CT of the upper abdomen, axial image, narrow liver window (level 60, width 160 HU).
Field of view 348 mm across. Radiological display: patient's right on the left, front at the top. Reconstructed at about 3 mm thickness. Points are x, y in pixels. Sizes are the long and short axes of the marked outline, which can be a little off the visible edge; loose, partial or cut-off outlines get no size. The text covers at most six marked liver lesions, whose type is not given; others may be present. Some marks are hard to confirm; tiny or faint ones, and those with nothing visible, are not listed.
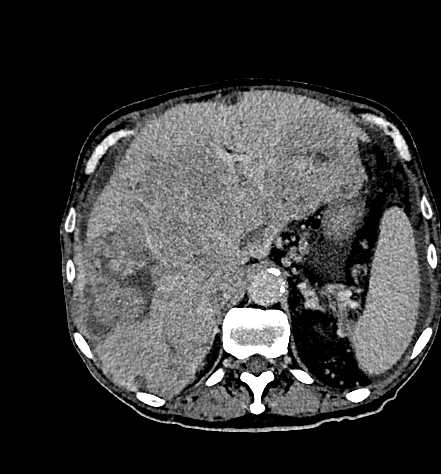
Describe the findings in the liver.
At least four marked liver lesions are seen on this slice. (1) Large heterogeneous mass, in the right hepatic lobe, at (143, 340). (2) Hypoattenuating lesion in the liver, at (255, 236). (3) Hypoattenuating lesion, 13 x 11 mm, in the left hepatic lobe, at (317, 157). (4) Mildly hypoattenuating lesion in the left lobe, at (300, 202).